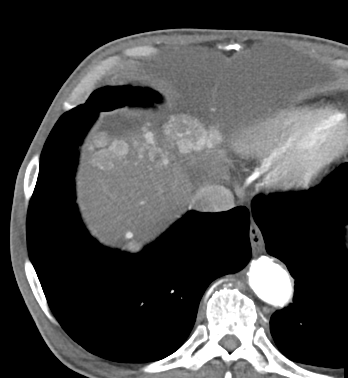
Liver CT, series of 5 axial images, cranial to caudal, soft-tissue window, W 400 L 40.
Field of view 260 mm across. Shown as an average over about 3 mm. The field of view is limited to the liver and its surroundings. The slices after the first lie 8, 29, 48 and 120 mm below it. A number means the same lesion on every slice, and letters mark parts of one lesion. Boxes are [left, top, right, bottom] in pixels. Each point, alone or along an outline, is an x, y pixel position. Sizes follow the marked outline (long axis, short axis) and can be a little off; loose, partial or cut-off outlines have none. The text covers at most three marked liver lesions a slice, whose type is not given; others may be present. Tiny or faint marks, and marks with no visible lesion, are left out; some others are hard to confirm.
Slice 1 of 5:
This slice shows four marked areas, which belong to two liver lesions. (1a) Hyperattenuating part, mostly in the left hepatic lobe, at (190, 137). This slice passes near its upper end. (1b) Rounded hyperattenuating part mainly in the right lobe, at (103, 153). It is larger on the slices below. (1c) Hyperattenuating part, in the liver, at (146, 145). This slice passes near its upper end. Part 1a's attenuation is about 85 HU; the adjacent liver is about 35 HU. Its attenuation is heterogeneous, from about 55 to 125 HU.
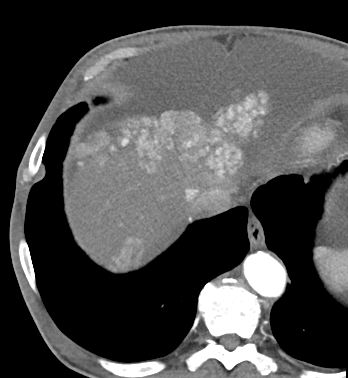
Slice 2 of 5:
This slice shows three marked liver lesions. (1) Hyperattenuating lesion, 155 x 51 mm overall, in the liver, within [71, 91, 270, 180]. (2) Hyperattenuating lesion, in the right lobe, at (132, 250). (3) 10 x 9 mm rounded hyperattenuating focal lesion in the liver, within [186, 189, 197, 200]. Lesion 1's attenuation is about 85 HU; the adjacent liver is about 40 HU. It is heterogeneous, ranging from about 45 to 130 HU.
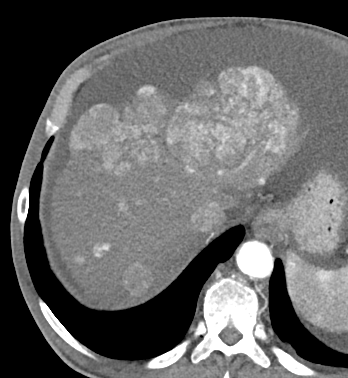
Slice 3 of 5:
This slice shows five marked liver lesions. (1) Lobulated hyperattenuating mass in the liver, 172 x 88 mm overall, within [70, 66, 298, 182]. (2) 25 x 22 mm rounded hyperattenuating lesion in the right lobe, posteriorly, within [123, 264, 150, 295]. (4) 13 x 11 mm hyperattenuating lesion in the right liver lobe, within [94, 241, 109, 255]. Lesion 1 is hyperattenuating to the liver parenchyma by about 55 HU (80 versus 25 HU). It is heterogeneous, ranging from about 45 to 130 HU.
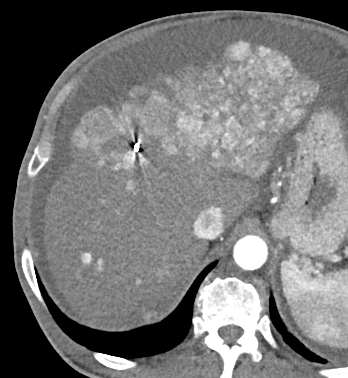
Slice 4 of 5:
Five marked liver lesions are seen on this slice. (1) Lobulated hyperattenuating mass in the liver, 195 x 100 mm overall, within [70, 39, 319, 191]. (5) Hyperattenuating focal lesion, 12 x 10 mm, in the right lobe, posteriorly, within [159, 266, 171, 280]. (6) 11 x 9 mm rounded hyperattenuating focal lesion in the right hepatic lobe, posteriorly, within [80, 252, 91, 265]. Lesion 1's attenuation is about 80 HU; the adjacent liver is about 30 HU. Its attenuation is heterogeneous, from about 35 to 140 HU.
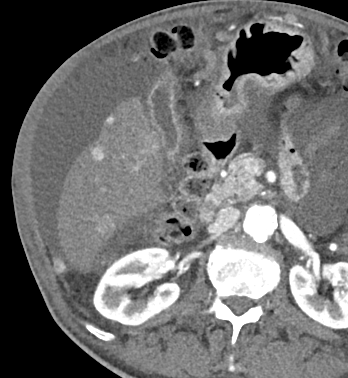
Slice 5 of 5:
Three marked liver lesions are seen on this slice. (7) 13 x 12 mm rounded hyperattenuating lesion in the right hepatic lobe, within [98, 216, 113, 232]. (8) 10 x 9 mm hyperattenuating focal lesion in the right lobe, anteriorly, within [105, 115, 116, 126]. (9) Oval hyperattenuating lesion, 11 x 8 mm, in the right lobe, within [92, 148, 103, 161]. Lesion 7 measures about 75 HU against about 50 HU in the liver around it.
Summary: More than 15 liver lesions are marked in the scan in both lobes.